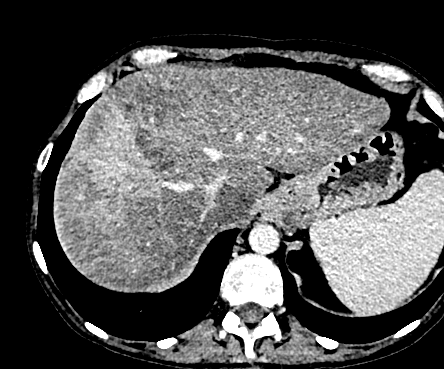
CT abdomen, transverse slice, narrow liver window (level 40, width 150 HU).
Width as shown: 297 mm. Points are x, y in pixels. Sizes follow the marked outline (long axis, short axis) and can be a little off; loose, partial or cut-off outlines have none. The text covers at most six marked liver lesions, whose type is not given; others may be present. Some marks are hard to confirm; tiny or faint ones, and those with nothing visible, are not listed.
{"findings": "There are at least three marked areas on this slice; they are parts of at least two liver lesions. (1a) Large hypoattenuating part, in the liver, at (148, 104). (2) Hypoattenuating lesion, in the liver, at (235, 202). It is larger on the slices below. (1b) Hypoattenuating part in the right hepatic lobe, toward the front, at (95, 122).", "appearance": "Part 1a is hypoattenuating to the liver parenchyma by about 20 HU (40 versus 60 HU). It may consist of adjoining lesions.", "impression": "Multiple liver lesions. All are hypoattenuating to the liver."}